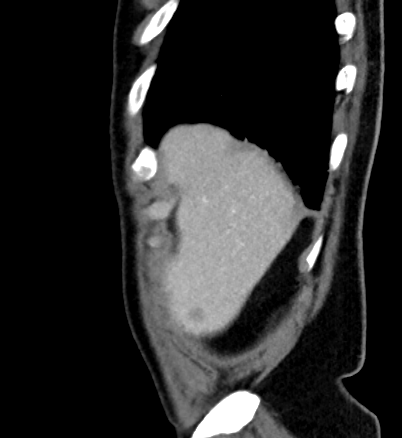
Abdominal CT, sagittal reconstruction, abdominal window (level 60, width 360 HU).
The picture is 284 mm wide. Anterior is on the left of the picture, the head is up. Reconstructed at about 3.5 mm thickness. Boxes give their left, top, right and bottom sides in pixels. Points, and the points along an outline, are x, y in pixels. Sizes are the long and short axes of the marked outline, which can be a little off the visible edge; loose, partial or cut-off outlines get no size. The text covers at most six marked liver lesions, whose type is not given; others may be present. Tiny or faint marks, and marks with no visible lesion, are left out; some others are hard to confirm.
Description: There is a rounded hypoattenuating lesion in the right hepatic lobe, measuring about 11 x 10 mm. Its attenuation is about 85 HU; the adjacent liver is about 120 HU. Outline: (194, 307) (199, 307) (203, 311) (203, 316) (199, 320) (191, 319) (189, 316) (191, 308).
Conclusion: Rounded hypoattenuating lesion, 1.1 cm, in the right hepatic lobe.